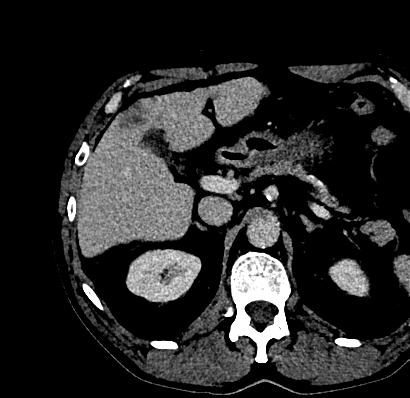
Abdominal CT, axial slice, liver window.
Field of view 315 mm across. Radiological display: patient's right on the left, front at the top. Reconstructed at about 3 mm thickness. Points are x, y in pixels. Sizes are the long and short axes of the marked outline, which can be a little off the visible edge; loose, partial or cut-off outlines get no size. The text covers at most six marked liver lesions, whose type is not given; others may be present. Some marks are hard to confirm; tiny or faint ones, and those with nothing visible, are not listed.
FINDINGS: Oval hypoattenuating lesion mostly in the right hepatic lobe, abutting the liver capsule, about 2.4 x 1.6 cm. Its attenuation is about 55 HU; the adjacent liver is about 80 HU.
Impression: Oval hypoattenuating lesion mostly in the right hepatic lobe, up to 2.4 cm here.